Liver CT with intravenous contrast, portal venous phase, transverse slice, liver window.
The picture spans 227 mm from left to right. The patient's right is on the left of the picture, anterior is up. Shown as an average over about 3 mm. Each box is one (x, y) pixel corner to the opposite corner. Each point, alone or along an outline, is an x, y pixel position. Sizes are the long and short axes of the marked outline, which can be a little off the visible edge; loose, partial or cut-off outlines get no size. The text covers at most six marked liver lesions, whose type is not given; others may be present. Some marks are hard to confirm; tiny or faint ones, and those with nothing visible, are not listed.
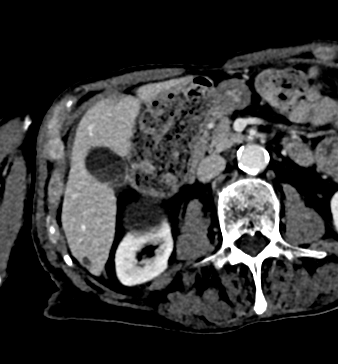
Findings: Two focal liver lesions are marked on this slice. (1) Hypoattenuating focal lesion in the right liver lobe, anteriorly, at (111, 97). (2) Hypoattenuating focal lesion, 0.6 cm, in the right lobe, posteriorly, outline 84,257 88,259 89,264 86,265 83,263 82,260. Lesion 1 measures about 80 HU against about 110 HU in the liver around it.
Impression: Two liver lesions in the right lobe on this slice.